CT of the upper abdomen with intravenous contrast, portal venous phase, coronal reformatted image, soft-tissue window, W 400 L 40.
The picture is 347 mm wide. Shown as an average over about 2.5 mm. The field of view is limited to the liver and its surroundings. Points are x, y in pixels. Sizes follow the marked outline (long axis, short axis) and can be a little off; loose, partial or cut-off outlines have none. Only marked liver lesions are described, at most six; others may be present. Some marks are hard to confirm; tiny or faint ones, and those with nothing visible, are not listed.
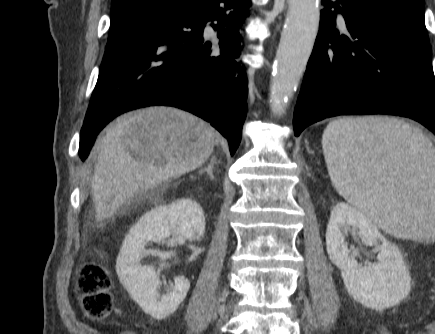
Findings: Ovoid hypoattenuating, poorly enhancing mass lesion in the right lobe, abutting the liver capsule, about 72 by 48 mm. Its attenuation is about 45 HU; the adjacent liver is about 80 HU.
Summary: Ovoid hypoattenuating, poorly enhancing mass lesion in the right lobe, 7.2 cm on this plane.